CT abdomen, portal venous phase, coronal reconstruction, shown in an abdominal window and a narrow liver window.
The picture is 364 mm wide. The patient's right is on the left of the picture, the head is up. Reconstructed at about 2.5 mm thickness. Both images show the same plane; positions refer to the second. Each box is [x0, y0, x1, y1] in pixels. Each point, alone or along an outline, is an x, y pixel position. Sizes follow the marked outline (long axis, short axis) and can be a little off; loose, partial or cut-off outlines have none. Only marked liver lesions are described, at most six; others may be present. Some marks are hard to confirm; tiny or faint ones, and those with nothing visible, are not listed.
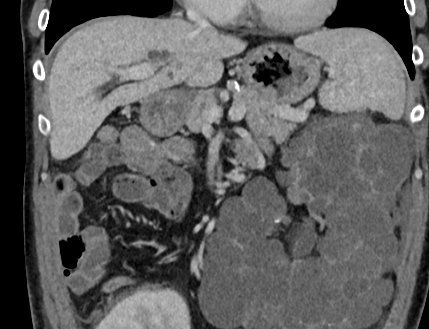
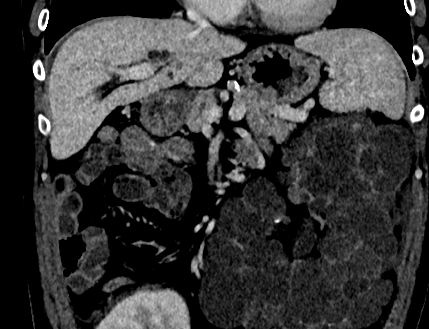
{"findings": "This plane shows at least two marked liver lesions. (1) 22 x 11 mm hypoattenuating focal lesion in the liver, within [147, 50, 172, 62]. (2) Hypoattenuating focal lesion, 6 mm, in the liver, within [168, 72, 173, 78]. Lesion 2 is too small to characterize.", "appearance": "Lesion 1's attenuation is about 25 HU; the adjacent liver is about 100 HU.", "impression": "Multiple liver lesions, up to 2.2 cm here."}